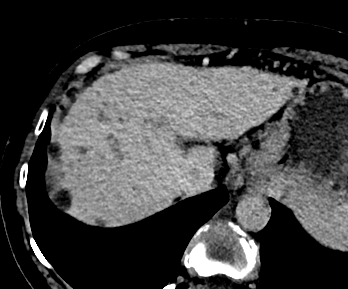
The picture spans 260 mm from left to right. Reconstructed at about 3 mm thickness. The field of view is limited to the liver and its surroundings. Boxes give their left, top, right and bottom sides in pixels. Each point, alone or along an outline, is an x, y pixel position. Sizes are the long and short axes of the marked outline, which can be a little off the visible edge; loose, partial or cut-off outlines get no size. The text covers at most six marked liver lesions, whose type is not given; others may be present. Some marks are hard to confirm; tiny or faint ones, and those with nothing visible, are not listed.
CT abdomen with intravenous contrast, portal venous phase, transverse slice, liver window, W 160 L 80.
{"findings": "At least three marked liver lesions are seen on this slice. (1) 1.5 x 1.3 cm round hypoattenuating focal lesion in the right liver lobe, toward the back, subcapsular, within left=54, top=189, right=71, bottom=207. (2) Hypoattenuating focal lesion, in the right lobe, at (102, 115). This slice passes near its lower end. (3) Hypoattenuating lesion, 0.7 cm, in the left hepatic lobe, within left=292, top=87, right=298, bottom=95. At this size, lesion 3 is too small to characterize.", "appearance": "Lesion 1 is hypoattenuating to the liver parenchyma by about 80 HU (10 versus 90 HU).", "impression": "Multiple liver lesions in both lobes, up to 1.5 cm here. All are hypoattenuating to the liver."}